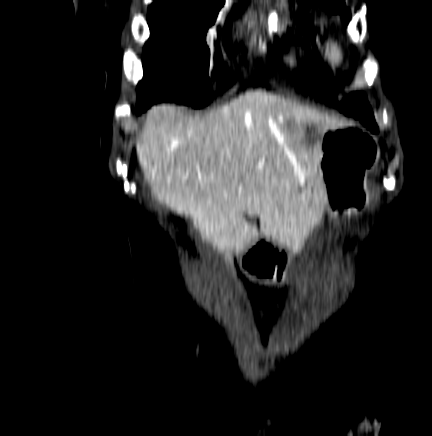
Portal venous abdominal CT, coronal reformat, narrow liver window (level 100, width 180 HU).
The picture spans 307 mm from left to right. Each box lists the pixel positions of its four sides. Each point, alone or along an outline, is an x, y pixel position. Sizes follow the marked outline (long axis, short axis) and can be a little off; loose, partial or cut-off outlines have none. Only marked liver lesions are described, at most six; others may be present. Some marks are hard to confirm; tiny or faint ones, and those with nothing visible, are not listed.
On this image: This plane shows two marked areas that join into one lesion outside it. (1a) Round hypoattenuating part, 15 by 12 mm, in the left liver lobe, within left=300, top=127, right=317, bottom=143. (1b) Hypoattenuating part, 9 mm, in the left liver lobe, within left=285, top=120, right=295, bottom=129. Part 1a is hypoattenuating to the liver parenchyma by about 45 HU (70 versus 115 HU).